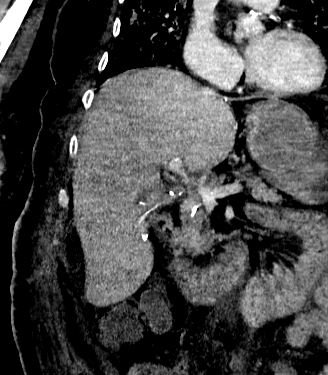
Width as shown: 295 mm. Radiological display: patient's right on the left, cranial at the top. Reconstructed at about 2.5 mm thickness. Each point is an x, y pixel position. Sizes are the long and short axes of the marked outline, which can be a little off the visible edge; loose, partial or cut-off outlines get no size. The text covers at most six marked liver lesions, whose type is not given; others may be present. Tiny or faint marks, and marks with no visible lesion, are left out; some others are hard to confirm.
CT of the upper abdomen, coronal reconstruction, narrow liver window (level 60, width 180 HU).
No liver lesion is outlined on this plane.